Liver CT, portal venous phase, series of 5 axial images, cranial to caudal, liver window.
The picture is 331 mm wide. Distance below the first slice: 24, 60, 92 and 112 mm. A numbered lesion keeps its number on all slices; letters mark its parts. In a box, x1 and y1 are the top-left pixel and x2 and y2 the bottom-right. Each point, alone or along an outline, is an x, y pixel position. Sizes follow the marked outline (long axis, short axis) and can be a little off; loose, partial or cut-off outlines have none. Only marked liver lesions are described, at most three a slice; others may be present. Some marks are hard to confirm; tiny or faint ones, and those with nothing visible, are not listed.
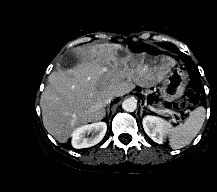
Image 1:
One marked liver lesion appears as two separate parts on this slice. (1a) Large lobulated hypoattenuating part in the left liver lobe, at (123, 59). (1b) 41 by 26 mm oval poorly enhancing, hypoattenuating part mainly in the right lobe, within x1=58 y1=51 x2=84 y2=69. Part 1a's attenuation is about 80 HU; the adjacent liver is about 100 HU. It could be a cluster of lesions or two adjacent lesions that have merged.
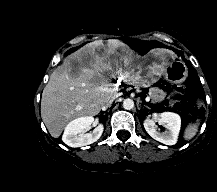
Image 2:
(1) Large hypoattenuating mass in the liver. It measures about 80 HU against about 105 HU in the liver around it. It may consist of adjoining lesions. It lies at (121, 58).
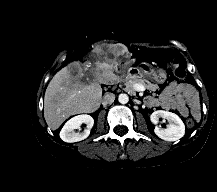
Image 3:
(1) This slice shows a large hypoattenuating mass lesion in the liver. Its attenuation is about 75 HU; the adjacent liver is about 100 HU. It may consist of adjoining lesions. Position: (119, 61).
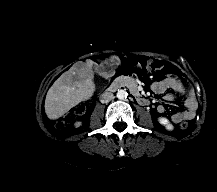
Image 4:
One marked liver lesion appears as three separate parts on this slice. (1a) Ovoid hypoattenuating part in the liver, at (108, 66). It is larger on the slices above. (1b) Hypoattenuating part in the right lobe, at (75, 77). This slice passes near its lower end. (1c) Mildly hypoattenuating part, in the liver, at (79, 66). This slice passes near its lower end. Part 1a is hypoattenuating to the liver parenchyma by about 40 HU (65 versus 105 HU).
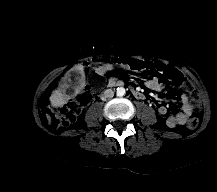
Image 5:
(1) There is a poorly enhancing, hypoattenuating mass lesion in the right hepatic lobe. It is larger on the slices above. It is hypoattenuating to the liver parenchyma by about 30 HU (60 versus 90 HU). It lies at (73, 78).
Impression: Marked liver lesions in both lobes; areas that are separate on one slice join above or below it.